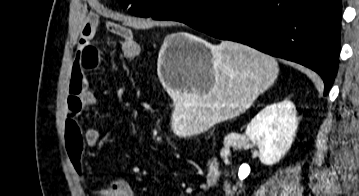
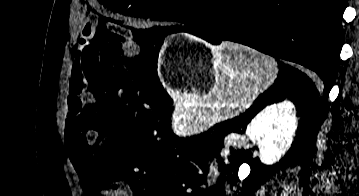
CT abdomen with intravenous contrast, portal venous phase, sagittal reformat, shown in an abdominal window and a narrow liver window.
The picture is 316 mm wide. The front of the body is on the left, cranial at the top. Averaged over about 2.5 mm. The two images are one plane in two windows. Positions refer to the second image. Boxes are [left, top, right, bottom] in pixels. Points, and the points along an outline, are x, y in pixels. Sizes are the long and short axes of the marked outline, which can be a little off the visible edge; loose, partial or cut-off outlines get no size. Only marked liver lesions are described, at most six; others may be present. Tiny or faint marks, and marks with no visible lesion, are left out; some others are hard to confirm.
A hypoattenuating, poorly enhancing lesion is seen in the liver, subcapsular; it measures about 60 x 49 mm on this plane. It measures about 40 HU against about 115 HU in the liver around it. Its outline runs through 176,34 187,35 192,39 204,43 210,49 213,83 211,88 204,95 172,95 173,89 169,87 163,80 160,71 162,55 166,46 167,39 170,36.